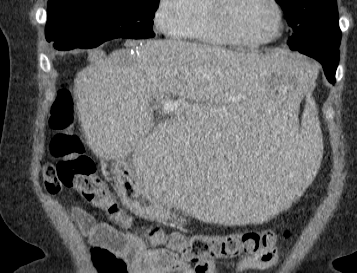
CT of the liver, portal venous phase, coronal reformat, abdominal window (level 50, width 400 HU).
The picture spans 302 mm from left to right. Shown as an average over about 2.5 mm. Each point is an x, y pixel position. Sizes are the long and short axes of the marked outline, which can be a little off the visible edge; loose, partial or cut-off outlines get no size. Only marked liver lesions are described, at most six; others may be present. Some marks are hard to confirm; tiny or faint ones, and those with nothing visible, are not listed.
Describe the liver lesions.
A lobulated hypoattenuating lesion is seen in the liver.
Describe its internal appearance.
It is hypoattenuating to the liver parenchyma by about 20 HU (65 versus 85 HU). It could be a cluster of lesions or two adjacent lesions that have merged.
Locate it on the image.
It lies at (284, 78).